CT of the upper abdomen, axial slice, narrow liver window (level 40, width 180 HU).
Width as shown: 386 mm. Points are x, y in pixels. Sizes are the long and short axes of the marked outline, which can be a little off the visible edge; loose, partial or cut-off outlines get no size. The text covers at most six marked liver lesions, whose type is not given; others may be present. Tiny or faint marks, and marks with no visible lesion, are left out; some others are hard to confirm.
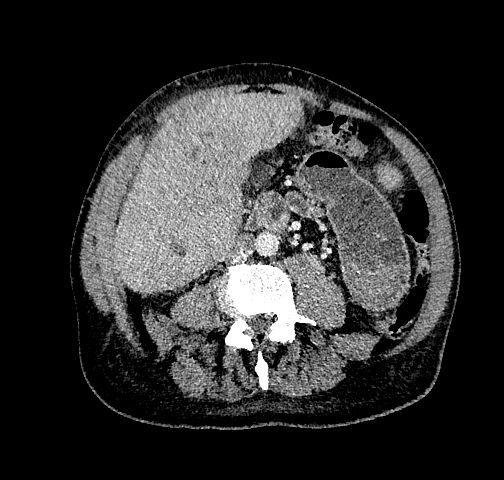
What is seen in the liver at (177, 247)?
Hypoattenuating lesion in the right liver lobe. Its attenuation is about 40 HU; the adjacent liver is about 70 HU.
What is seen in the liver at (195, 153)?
Hypoattenuating lesion in the liver, about 8 x 6 mm.